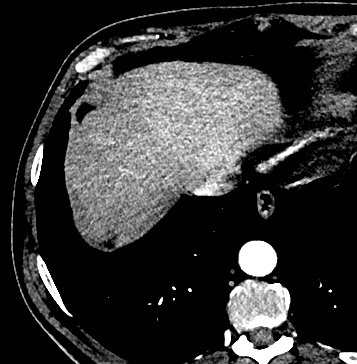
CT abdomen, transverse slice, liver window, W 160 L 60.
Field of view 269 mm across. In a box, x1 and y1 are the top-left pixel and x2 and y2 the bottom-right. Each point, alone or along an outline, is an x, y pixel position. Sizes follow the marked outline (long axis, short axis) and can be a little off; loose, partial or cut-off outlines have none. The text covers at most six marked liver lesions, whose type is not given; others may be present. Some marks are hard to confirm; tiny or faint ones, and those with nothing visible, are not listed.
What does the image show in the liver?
A lesion is seen in the right lobe, posteriorly, subcapsular; it measures about 0.9 x 0.7 cm on this slice. It is too small to characterize.
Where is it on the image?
Outline: 104,240 111,241 113,243 113,247 111,249 105,248 103,246.